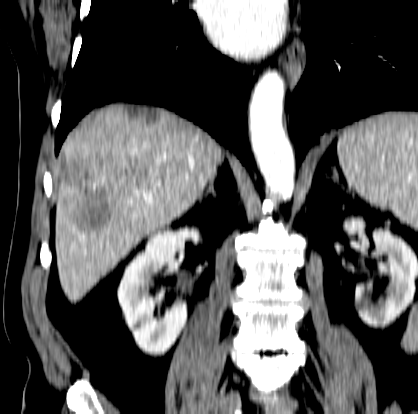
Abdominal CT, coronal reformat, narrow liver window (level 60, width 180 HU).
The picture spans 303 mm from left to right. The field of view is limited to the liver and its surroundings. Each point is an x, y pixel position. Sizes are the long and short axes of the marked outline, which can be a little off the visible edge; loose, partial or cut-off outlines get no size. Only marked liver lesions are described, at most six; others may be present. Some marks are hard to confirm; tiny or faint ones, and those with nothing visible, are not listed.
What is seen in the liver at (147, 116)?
Hypoattenuating focal lesion in the right liver lobe, about 23 x 11 mm. Its attenuation is about 45 HU; the adjacent liver is about 85 HU.
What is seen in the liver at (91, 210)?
Hypoattenuating lesion in the right lobe. It measures about 65 HU against about 90 HU in the liver around it. It may consist of adjoining lesions.